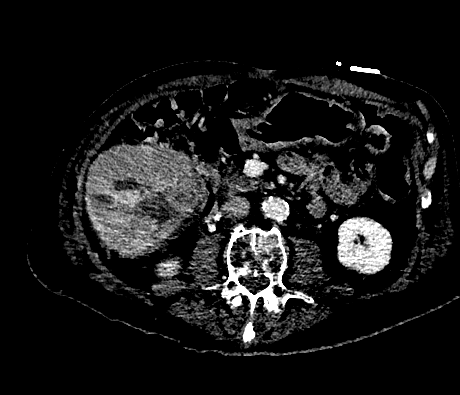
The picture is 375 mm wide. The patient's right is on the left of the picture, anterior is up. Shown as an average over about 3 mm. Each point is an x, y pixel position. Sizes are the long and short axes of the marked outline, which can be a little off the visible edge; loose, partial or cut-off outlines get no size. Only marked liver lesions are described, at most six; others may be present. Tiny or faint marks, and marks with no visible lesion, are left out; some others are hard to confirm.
CT of the liver, portal venous phase, axial image, narrow liver window (level 90, width 160 HU).
{"findings": "There is a round lesion mostly in the right hepatic lobe, subcapsular, measuring about 91 x 79 mm.", "appearance": "It enhances only in part, measuring from about 35 to 110 HU.", "impression": "Round lesion mostly in the right hepatic lobe, 9.1 cm on this slice."}